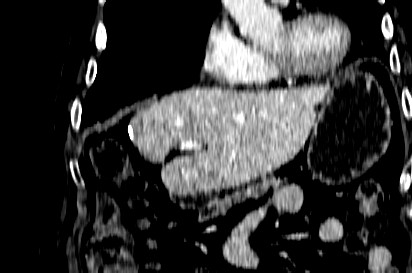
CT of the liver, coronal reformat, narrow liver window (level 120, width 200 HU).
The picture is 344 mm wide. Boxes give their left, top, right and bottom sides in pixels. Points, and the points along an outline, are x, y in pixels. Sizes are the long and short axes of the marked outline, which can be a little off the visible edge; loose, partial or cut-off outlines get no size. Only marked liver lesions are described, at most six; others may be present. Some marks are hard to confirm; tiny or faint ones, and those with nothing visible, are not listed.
FINDINGS: There is a hypoattenuating lesion in the liver. It lies at (318, 109).
Impression: Hypoattenuating lesion in the liver.